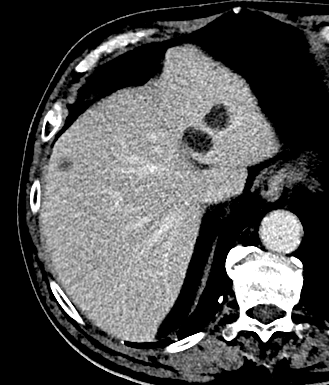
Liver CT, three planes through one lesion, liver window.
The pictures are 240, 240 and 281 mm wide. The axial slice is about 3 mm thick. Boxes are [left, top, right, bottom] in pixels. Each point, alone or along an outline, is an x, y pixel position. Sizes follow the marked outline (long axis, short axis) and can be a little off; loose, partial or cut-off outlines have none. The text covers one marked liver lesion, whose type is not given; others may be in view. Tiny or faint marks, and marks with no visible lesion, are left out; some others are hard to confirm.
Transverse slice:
Hypoattenuating focal lesion mostly in the left hepatic lobe, about 20 x 19 mm. Its attenuation is about 15 HU; the adjacent liver is about 85 HU. It is well circumscribed. It lies within [204, 104, 229, 129].
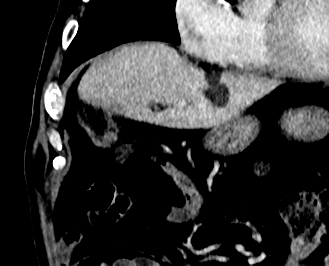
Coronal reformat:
30 x 18 mm. Its bounding box is [204, 68, 229, 107].
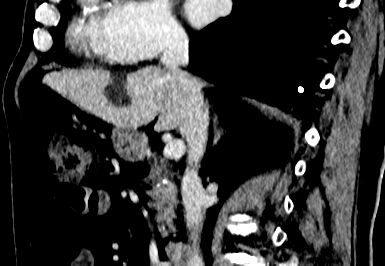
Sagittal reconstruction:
28 x 18 mm. It lies within [104, 70, 130, 107].
IMPRESSION: The lesion has a longest axial diameter of 21 mm over all slices, spans 29 mm from top to bottom and holds about 5 mL.